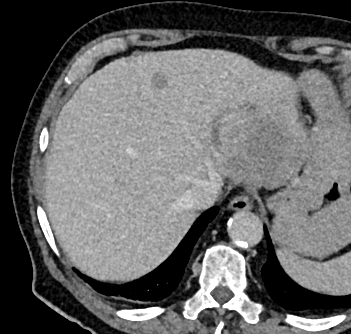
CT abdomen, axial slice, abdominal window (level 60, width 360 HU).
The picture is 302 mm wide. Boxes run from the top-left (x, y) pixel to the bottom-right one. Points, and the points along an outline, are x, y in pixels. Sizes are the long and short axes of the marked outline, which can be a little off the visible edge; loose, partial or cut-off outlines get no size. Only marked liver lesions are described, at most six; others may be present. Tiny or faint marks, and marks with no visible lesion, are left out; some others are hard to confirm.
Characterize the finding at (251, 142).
Large hypoattenuating mass in the left liver lobe. It measures about 75 HU against about 100 HU in the liver around it.
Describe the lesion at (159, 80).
Hypoattenuating lesion in the left liver lobe, about 1.5 x 1.4 cm. It is hypoattenuating to the liver parenchyma by about 40 HU (70 versus 110 HU).
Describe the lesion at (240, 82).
Hypoattenuating lesion in the left lobe. It is larger on the slices above.